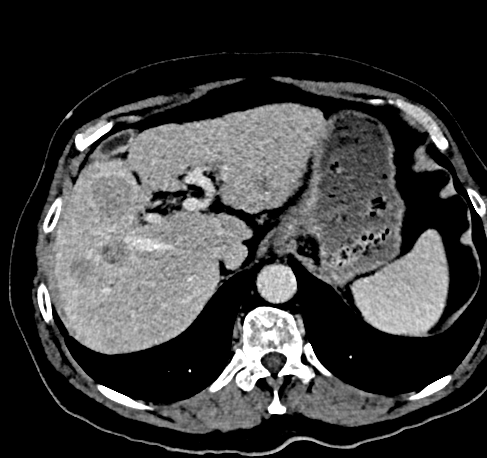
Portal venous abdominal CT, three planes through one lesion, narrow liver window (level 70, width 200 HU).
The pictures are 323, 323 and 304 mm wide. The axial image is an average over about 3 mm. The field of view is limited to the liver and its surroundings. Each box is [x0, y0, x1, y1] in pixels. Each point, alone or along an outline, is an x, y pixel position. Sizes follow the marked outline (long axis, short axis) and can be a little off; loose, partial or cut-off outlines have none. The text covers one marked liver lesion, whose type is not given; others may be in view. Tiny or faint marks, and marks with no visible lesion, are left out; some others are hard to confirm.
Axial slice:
This slice shows a round hypoattenuating focal lesion in the right lobe, about 29 by 26 mm. It measures about 80 HU against about 100 HU in the liver around it. Its edge follows 103,177 118,177 123,179 130,186 130,203 125,212 118,217 108,217 103,214 98,209 93,199 93,184 98,179.
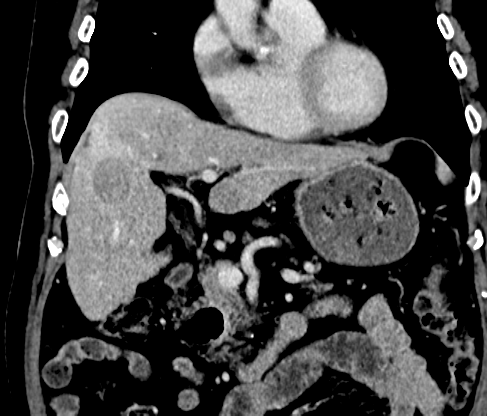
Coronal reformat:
30 by 26 mm. Its outline runs through 106,158 118,158 119,160 124,161 129,167 130,187 129,192 124,198 114,199 113,201 105,201 95,193 93,187 93,173 97,164.
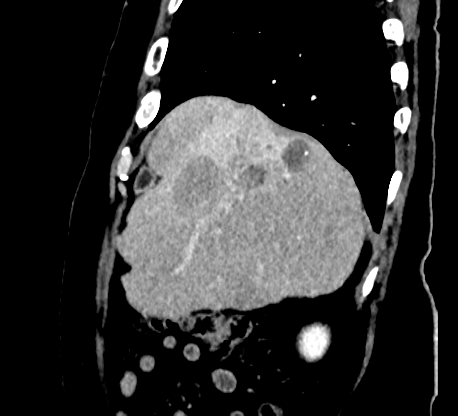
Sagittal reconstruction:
It lies at (198, 180).
Summary: Round hypoattenuating focal lesion in the right lobe.